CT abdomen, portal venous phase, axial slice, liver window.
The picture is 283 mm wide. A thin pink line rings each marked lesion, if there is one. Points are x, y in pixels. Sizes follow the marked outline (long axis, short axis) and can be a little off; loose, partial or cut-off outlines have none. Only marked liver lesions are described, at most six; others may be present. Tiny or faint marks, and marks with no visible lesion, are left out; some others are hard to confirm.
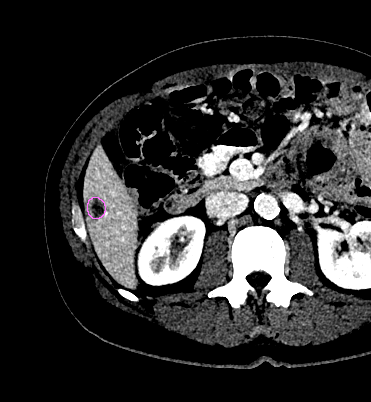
{"findings": "This slice shows a round hypoattenuating, poorly enhancing lesion in the right lobe, about 15 x 13 mm.", "appearance": "It is hypoattenuating to the liver parenchyma by about 75 HU (45 versus 120 HU).", "impression": "Round hypoattenuating, poorly enhancing lesion in the right lobe, 1.5 cm on this slice."}